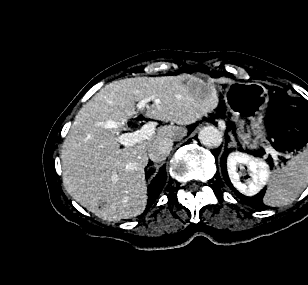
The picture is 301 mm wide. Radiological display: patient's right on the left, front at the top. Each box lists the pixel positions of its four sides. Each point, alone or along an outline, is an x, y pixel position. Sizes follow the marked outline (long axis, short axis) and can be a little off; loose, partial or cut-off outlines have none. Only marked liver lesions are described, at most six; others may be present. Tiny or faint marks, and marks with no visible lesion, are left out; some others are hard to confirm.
CT abdomen with intravenous contrast, portal venous phase, axial image, liver window.
FINDINGS: This slice shows two marked liver lesions. (1) 30 by 22 mm oval hypoattenuating mass mainly in the left lobe, within left=182, top=77, right=209, bottom=99. (2) 9 mm hypoattenuating lesion in the right lobe, toward the back, within left=98, top=201, right=106, bottom=208. Lesion 1 measures about 95 HU against about 115 HU in the liver around it.
Impression: Two liver lesions in both lobes, the largest 3.0 cm on this slice.